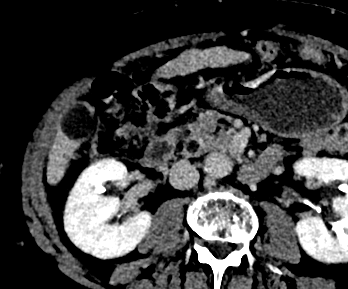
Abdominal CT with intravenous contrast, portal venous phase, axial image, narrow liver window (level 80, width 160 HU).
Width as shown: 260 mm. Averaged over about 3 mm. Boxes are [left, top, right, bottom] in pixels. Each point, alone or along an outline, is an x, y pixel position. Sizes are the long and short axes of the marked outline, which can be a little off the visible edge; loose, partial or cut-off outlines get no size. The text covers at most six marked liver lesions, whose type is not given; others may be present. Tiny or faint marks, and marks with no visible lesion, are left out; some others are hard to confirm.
Findings: Hypoattenuating lesion in the right liver lobe, about 2.4 x 2.1 cm. Its attenuation is about 5 HU; the adjacent liver is about 70 HU. Its edge follows 74,108 84,109 88,113 89,117 89,130 85,135 79,138 74,138 70,136 62,126 62,121 65,114.
Summary: Hypoattenuating lesion in the right liver lobe, 2.4 cm on this slice.